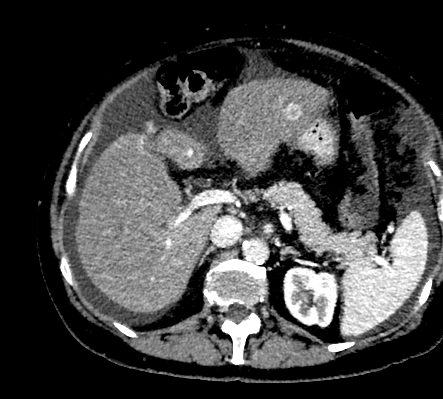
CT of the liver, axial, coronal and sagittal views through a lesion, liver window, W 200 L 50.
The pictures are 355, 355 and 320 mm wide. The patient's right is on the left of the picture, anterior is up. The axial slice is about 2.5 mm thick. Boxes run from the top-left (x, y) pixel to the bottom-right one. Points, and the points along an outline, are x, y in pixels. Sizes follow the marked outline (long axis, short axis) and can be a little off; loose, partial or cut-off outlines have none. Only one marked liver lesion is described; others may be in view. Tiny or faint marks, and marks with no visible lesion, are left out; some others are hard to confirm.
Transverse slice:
There is a hyperattenuating lesion in the left hepatic lobe, measuring about 1.5 x 1.4 cm. It is hyperattenuating to the liver parenchyma by about 40 HU (100 versus 60 HU). Outline: 289,103 295,103 300,107 301,113 297,119 291,120 286,117 284,112 285,106.
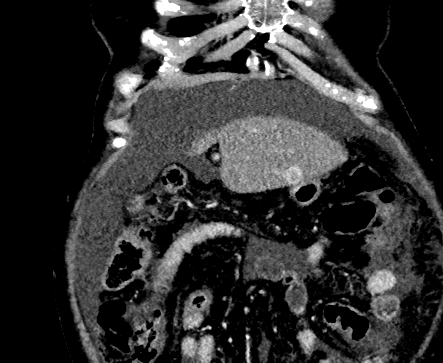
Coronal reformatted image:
1.5 x 1.4 cm. Its outline runs through 291,166 297,167 301,173 299,181 295,183 287,182 284,175 287,168.
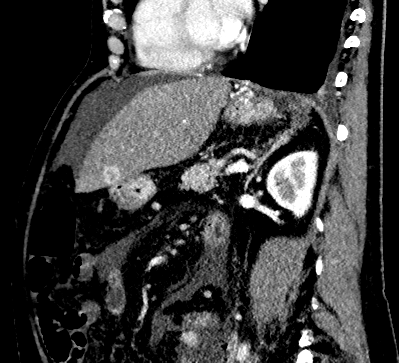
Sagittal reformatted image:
1.5 x 1.5 cm. Outline: 109,166 114,166 118,169 120,177 117,182 107,183 104,180 103,171 105,168.
Impression: The lesion has a longest axial diameter of 15 mm over all slices, spans 14 mm from top to bottom and holds about 1.6 mL.